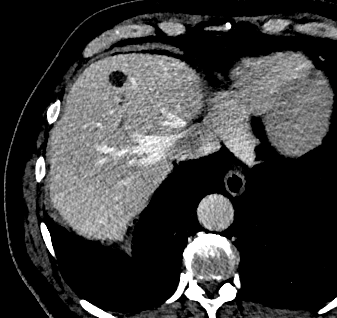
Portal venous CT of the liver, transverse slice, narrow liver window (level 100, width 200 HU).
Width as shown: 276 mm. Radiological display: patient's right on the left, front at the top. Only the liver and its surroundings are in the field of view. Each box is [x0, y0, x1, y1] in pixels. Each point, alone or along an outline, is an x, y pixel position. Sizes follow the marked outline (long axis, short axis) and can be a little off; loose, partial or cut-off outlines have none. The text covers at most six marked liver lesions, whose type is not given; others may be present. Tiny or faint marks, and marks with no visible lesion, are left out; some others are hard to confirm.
Description: There is a round hypoattenuating lesion in the liver, measuring about 15 x 12 mm. Its attenuation is about 10 HU; the adjacent liver is about 120 HU. It is well circumscribed. Outline: 115,71 123,73 126,77 125,81 121,85 114,85 109,80 110,74.
Conclusion: Round hypoattenuating lesion in the liver, up to 1.5 cm here.